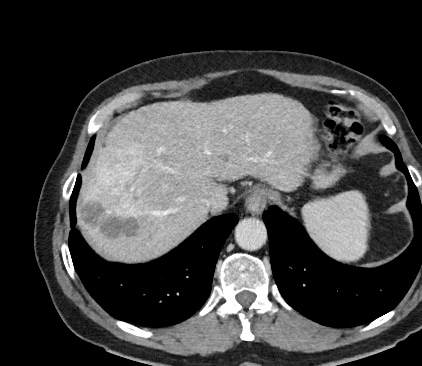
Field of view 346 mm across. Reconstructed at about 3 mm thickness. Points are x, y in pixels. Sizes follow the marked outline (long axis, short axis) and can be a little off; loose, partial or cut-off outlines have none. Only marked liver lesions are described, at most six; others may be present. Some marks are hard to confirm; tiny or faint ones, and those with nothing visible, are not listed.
Portal venous abdominal CT, transverse slice, soft-tissue window.
On this image: A lobulated poorly enhancing, hypoattenuating mass is seen in the liver; it measures about 5.2 x 2.1 cm overall on this slice. Its attenuation is about 50 HU; the adjacent liver is about 115 HU. It may consist of adjoining lesions. Its margin is well defined.
Conclusion: Lobulated poorly enhancing, hypoattenuating mass, 5.2 cm, in the liver.